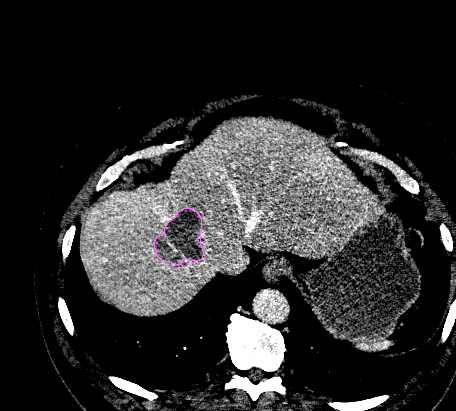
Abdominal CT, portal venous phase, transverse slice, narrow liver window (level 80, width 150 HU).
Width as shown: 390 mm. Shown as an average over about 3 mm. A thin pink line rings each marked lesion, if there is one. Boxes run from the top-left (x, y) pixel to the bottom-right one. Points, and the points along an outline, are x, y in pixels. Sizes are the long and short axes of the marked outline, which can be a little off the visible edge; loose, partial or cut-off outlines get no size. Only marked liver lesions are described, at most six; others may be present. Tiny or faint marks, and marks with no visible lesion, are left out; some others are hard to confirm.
- Findings: Poorly enhancing, hypoattenuating mass lesion in the liver, about 50 x 39 mm.
- Appearance: It is hypoattenuating to the liver parenchyma by about 50 HU (45 versus 95 HU).
- Impression: Poorly enhancing, hypoattenuating mass lesion, 5.0 cm, in the liver.